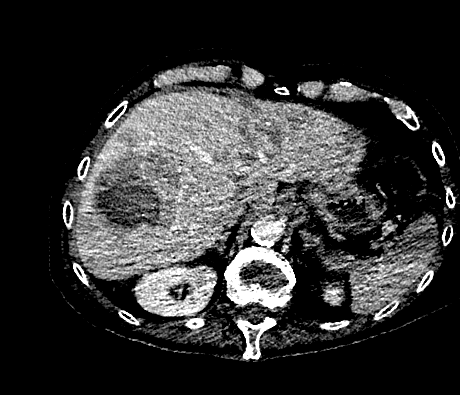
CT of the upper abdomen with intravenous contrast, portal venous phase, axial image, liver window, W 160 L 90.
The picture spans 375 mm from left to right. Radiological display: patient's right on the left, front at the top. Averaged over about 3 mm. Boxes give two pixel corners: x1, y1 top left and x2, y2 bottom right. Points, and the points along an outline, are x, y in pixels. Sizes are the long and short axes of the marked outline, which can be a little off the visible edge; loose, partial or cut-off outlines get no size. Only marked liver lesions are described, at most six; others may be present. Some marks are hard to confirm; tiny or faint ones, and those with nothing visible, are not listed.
This slice shows at least three marked areas, which belong to at least two liver lesions. (1a) Large lobulated hypoattenuating part in the right liver lobe, at (123, 197). (2) Large faintly hypoattenuating lesion in the left lobe, at (257, 132). (1b) Hypoattenuating part, in the right lobe, anteriorly, at (126, 138). Part 1a is hypoattenuating to the liver parenchyma by about 45 HU (65 versus 110 HU). It is partially enhancing, ranging from about 30 to 105 HU. Its outline is notched, as when neighboring lesions touch.